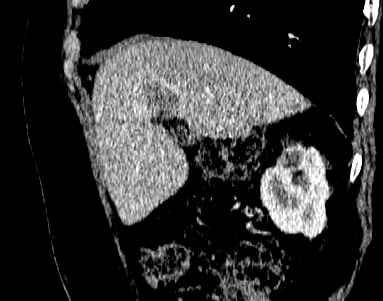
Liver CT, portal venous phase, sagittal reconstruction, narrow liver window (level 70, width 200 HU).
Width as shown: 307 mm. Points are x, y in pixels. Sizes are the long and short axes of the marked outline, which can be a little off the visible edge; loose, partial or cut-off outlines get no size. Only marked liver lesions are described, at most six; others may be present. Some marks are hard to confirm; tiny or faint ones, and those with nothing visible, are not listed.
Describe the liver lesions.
A hypoattenuating mass is seen in the right liver lobe; it measures about 32 x 26 mm on this plane.
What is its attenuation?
It measures about 60 HU against about 100 HU in the liver around it. It is partially enhancing, ranging from about 25 to 95 HU.